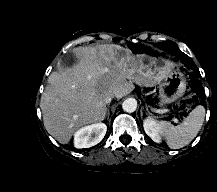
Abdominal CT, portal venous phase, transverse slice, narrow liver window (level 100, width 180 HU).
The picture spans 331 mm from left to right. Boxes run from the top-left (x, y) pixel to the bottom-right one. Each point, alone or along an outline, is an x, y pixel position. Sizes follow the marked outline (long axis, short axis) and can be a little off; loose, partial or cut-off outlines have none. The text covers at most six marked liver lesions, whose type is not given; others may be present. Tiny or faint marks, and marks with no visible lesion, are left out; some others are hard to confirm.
On this image: This slice shows two marked areas that join into one lesion outside it. (1a) Large mildly hypoattenuating part in the left lobe, at (144, 63). (1b) 29 x 23 mm poorly enhancing, hypoattenuating part mainly in the right lobe, within (60, 52) to (78, 67). Part 1a is hypoattenuating to the liver parenchyma by about 15 HU (85 versus 100 HU). It may consist of adjoining lesions.